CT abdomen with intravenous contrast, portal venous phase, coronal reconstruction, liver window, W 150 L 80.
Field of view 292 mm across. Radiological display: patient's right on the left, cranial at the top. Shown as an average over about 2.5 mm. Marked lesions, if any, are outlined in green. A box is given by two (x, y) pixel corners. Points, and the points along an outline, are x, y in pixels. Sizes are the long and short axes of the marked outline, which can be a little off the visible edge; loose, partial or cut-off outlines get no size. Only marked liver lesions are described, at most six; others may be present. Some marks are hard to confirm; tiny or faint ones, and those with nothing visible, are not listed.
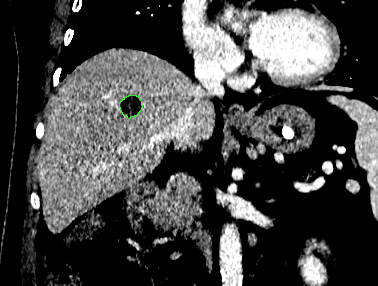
A rounded hypoattenuating focal lesion is seen in the right lobe; it measures about 17 x 16 mm on this plane. It is hypoattenuating to the liver parenchyma by about 90 HU (0 versus 90 HU). It is well defined.